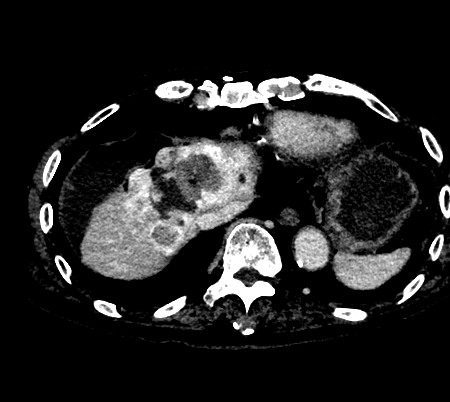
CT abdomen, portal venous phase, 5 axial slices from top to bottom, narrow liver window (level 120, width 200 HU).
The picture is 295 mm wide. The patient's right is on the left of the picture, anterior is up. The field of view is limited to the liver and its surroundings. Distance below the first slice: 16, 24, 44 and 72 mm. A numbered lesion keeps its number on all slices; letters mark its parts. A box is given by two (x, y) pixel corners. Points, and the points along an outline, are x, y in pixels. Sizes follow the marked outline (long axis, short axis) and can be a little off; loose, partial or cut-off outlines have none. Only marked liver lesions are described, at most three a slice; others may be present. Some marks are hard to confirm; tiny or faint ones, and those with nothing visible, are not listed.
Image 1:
(1) This slice shows a large mass lesion with heterogeneous enhancement mostly in the right hepatic lobe. It is partially enhancing, ranging from about 35 to 195 HU. Location on the image: (169, 200).
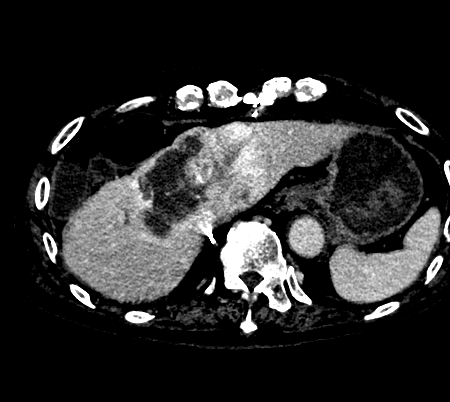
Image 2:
(1) Lesion with heterogeneous enhancement in the liver, subcapsular, about 96 by 65 mm. It is partially enhancing, ranging from about 35 to 195 HU. Position: (136, 121)-(267, 236).
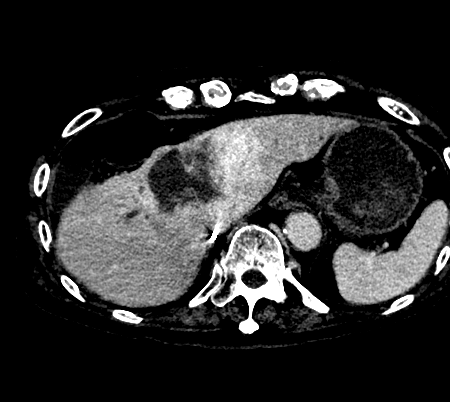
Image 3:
(1) Large heterogeneously enhancing mass lesion in the liver, subcapsular. It is partially enhancing, ranging from about 35 to 190 HU. Location on the image: (215, 173).
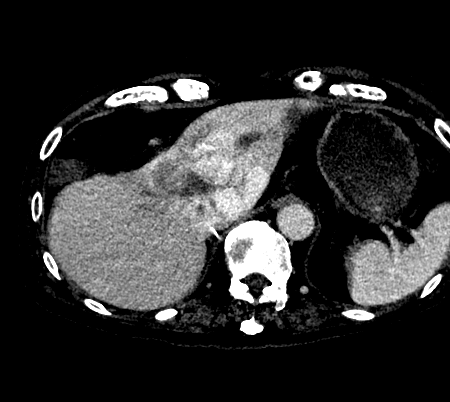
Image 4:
(1) There is a large lesion with heterogeneous enhancement in the liver. It ranges from about 75 to 200 HU. Location on the image: (220, 181).
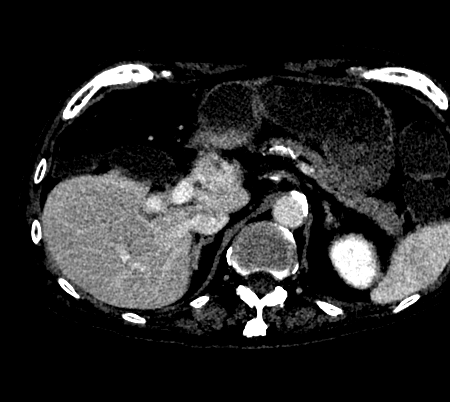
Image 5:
(1) Slightly hyperattenuating lesion in the liver, subcapsular. It is larger on the slices above. It measures about 145 HU against about 130 HU in the liver around it. It enhances unevenly, from about 110 to 170 HU. Position: (218, 180).
Conclusion: One marked liver lesion is seen on these slices.